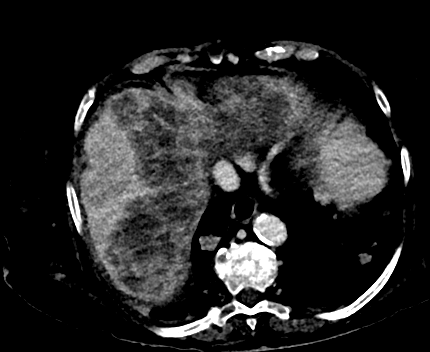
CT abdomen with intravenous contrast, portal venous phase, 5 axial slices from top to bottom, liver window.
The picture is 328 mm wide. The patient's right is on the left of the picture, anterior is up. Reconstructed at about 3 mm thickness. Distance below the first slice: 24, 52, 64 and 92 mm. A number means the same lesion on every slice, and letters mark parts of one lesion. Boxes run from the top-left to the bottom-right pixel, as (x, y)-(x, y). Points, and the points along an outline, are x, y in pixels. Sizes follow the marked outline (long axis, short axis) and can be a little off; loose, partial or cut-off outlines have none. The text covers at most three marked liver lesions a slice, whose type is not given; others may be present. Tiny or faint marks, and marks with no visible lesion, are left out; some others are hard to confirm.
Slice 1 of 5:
This slice shows two marked areas that join into one lesion outside it. (1a) Hypoattenuating part in the liver, 19.2 x 9.7 cm overall, within (107, 77)-(291, 298). (1b) Hypoattenuating part, in the liver, at (184, 88). Part 1a is hypoattenuating to the liver parenchyma by about 45 HU (60 versus 105 HU). It enhances only in part, measuring from about 30 to 90 HU.
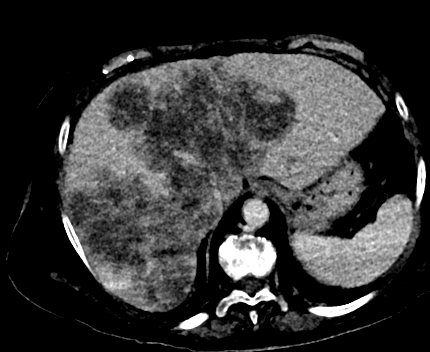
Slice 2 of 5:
(1) A hypoattenuating mass lesion is seen in the liver; it measures about 19.4 x 13.9 cm overall on this slice. It is hypoattenuating to the liver parenchyma by about 50 HU (60 versus 110 HU). It is partially enhancing, ranging from about 35 to 95 HU. It lies within (67, 61)-(296, 309).
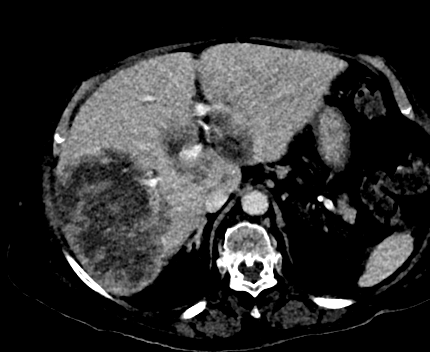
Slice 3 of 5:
This slice shows three marked areas that join into one lesion outside it. (1a) 10.9 x 8.5 cm hypoattenuating part in the right lobe, within (49, 149)-(169, 289). (1b) Poorly enhancing, hypoattenuating part, 4.4 x 2.9 cm, in the liver, within (213, 113)-(253, 164). (1c) Hypoattenuating part, 4.9 x 2.5 cm overall, in the liver, outline (171, 124) (178, 127) (189, 128) (192, 134) (190, 143) (180, 154) (180, 157) (185, 162) (192, 163) (201, 157) (209, 159) (210, 164) (206, 169) (206, 176) (202, 180) (197, 182) (188, 174) (178, 172) (174, 168) (172, 160) (166, 154) (162, 144) (162, 135). Part 1a measures about 55 HU against about 110 HU in the liver around it. It enhances only in part, measuring from about 30 to 90 HU.
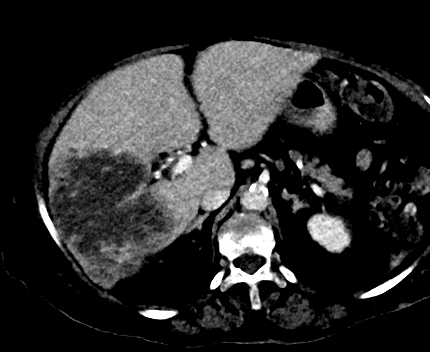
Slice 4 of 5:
(1) Hypoattenuating mass lesion in the right hepatic lobe, about 10.8 x 8.4 cm. It measures about 45 HU against about 110 HU in the liver around it. It is partially enhancing, ranging from about 30 to 85 HU. Position: (49, 149)-(174, 285).
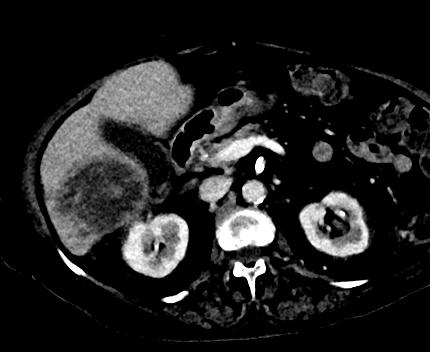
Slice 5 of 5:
(1) Large hypoattenuating lesion in the right hepatic lobe. This slice passes near its lower end. It measures about 45 HU against about 105 HU in the liver around it. It is partially enhancing, ranging from about 30 to 80 HU. Position: (98, 194).
Impression: Marked liver lesions in both lobes; areas that are separate on one slice join above or below it.